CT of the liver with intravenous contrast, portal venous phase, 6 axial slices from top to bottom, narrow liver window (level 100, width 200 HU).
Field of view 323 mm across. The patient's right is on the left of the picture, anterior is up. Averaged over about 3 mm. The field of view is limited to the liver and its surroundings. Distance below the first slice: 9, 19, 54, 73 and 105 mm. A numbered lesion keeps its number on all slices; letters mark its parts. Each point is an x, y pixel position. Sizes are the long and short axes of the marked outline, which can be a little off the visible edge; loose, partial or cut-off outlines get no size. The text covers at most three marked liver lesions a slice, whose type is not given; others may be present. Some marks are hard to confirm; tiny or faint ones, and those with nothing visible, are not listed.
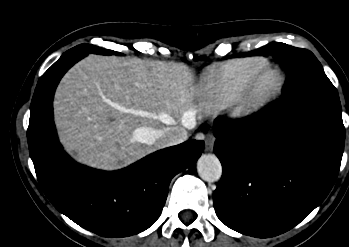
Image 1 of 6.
Two focal liver lesions are marked on this slice. (1) Hypoattenuating lesion, 0.6 cm, in the right hepatic lobe, abutting the liver capsule, at (74, 152). (2) Hypoattenuating focal lesion, 0.7 x 0.5 cm, in the right hepatic lobe, at (110, 119). At this size, both are too small to characterize.
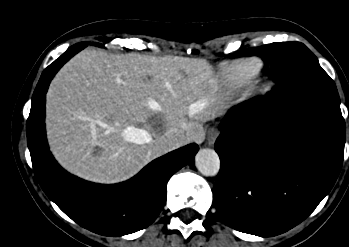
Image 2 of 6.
Three marked liver lesions are seen on this slice. (3) Rounded hypoattenuating focal lesion, 2.2 x 1.9 cm, in the liver, at (156, 122). (4) 1.0 x 1.0 cm round hypoattenuating lesion in the right lobe, at (97, 150). (5) Hypoattenuating focal lesion in the liver, at (149, 77). Lesion 3 is hypoattenuating to the liver parenchyma by about 35 HU (80 versus 115 HU).
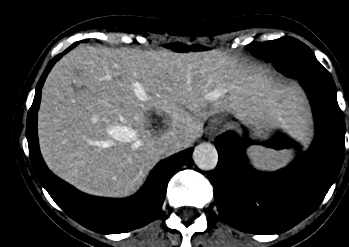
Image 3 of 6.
At least three marked liver lesions are seen on this slice. (3) 2.8 x 2.6 cm round hypoattenuating lesion in the liver, at (156, 122). (6) 0.9 cm hypoattenuating focal lesion in the liver, at (208, 107). (7) Hypoattenuating lesion in the right liver lobe, at (82, 87). Lesion 3's attenuation is about 70 HU; the adjacent liver is about 110 HU.
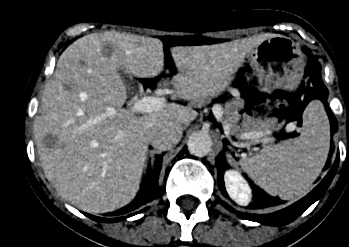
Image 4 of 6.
This slice shows at least four marked liver lesions. (8) 1.6 x 1.5 cm round hypoattenuating lesion in the right liver lobe, at (50, 141). (9) 1.4 x 1.2 cm hypoattenuating focal lesion in the liver, at (107, 49). (10) Hypoattenuating focal lesion, 1.2 x 0.9 cm, in the right liver lobe, toward the front, at (69, 86). Lesion 8's attenuation is about 80 HU; the adjacent liver is about 110 HU.
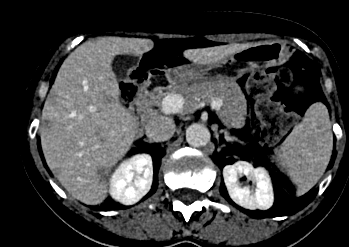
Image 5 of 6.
At least two marked liver lesions are seen on this slice. (11) 0.8 cm hypoattenuating lesion in the right liver lobe, at (47, 123). (12) Hypoattenuating focal lesion in the right lobe, posteriorly, at (101, 172). Lesion 11 is too small to characterize.
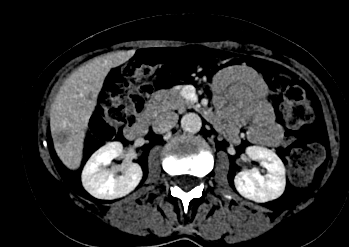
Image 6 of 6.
This slice shows two marked liver lesions. (13) Rounded hypoattenuating focal lesion, 1.5 x 1.3 cm, in the right liver lobe, at (62, 136). (14) 0.7 cm hypoattenuating lesion in the right lobe, at (89, 96). Lesion 14 is too small to characterize. Lesion 13's attenuation is about 80 HU; the adjacent liver is about 110 HU.
IMPRESSION: More than 15 liver lesions are marked in the scan. The largest spans 26 mm transverse, 28 mm anteroposterior and 31 mm craniocaudal, volume about 11 mL.